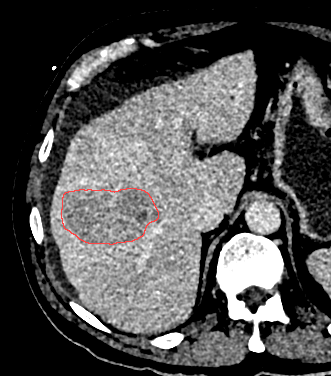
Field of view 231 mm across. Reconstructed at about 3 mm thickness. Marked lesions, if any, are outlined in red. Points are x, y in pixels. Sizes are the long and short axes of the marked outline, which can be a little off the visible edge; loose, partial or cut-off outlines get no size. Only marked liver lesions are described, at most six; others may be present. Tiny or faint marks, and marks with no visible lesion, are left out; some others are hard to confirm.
Abdominal CT, portal venous phase, transverse slice, liver window, W 160 L 80.
Description: There is an ovoid hypoattenuating mass in the right lobe, measuring about 68 x 38 mm. It measures about 90 HU against about 110 HU in the liver around it.
Summary: Ovoid hypoattenuating mass in the right lobe, up to 6.8 cm here.